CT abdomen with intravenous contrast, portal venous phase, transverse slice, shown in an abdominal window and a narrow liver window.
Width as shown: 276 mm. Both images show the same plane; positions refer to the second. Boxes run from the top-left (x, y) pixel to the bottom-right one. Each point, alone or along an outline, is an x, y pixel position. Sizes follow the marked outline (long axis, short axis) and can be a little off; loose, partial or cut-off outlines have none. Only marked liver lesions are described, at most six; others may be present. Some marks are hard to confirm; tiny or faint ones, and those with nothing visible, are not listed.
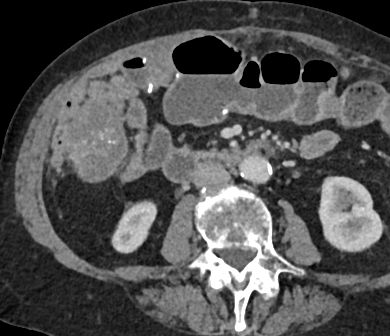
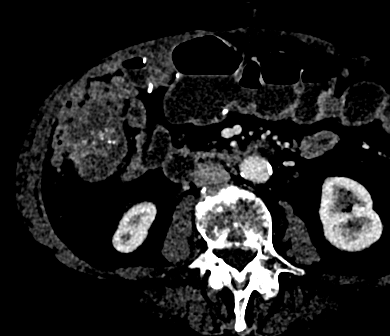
Findings: There is a large oval lesion in the right lobe, subcapsular. This slice passes near its lower end. It enhances only in part, measuring from about 35 to 90 HU. Position: (95, 137).
IMPRESSION: Large oval lesion in the right lobe on this slice.